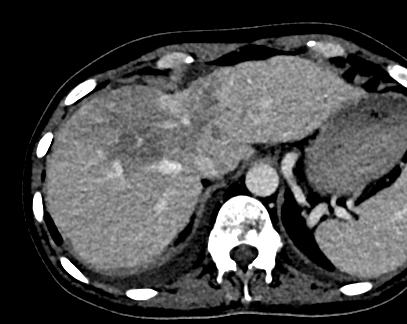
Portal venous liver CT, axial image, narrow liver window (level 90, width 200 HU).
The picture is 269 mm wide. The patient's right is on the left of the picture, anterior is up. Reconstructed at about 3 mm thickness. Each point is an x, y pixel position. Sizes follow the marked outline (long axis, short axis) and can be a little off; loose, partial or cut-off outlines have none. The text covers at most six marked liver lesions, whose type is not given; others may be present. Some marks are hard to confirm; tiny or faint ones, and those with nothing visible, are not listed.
A large lobulated mildly hypoattenuating mass lesion is seen mostly in the right hepatic lobe. It measures about 80 HU against about 95 HU in the liver around it. It may consist of adjoining lesions. Location on the image: (130, 124).